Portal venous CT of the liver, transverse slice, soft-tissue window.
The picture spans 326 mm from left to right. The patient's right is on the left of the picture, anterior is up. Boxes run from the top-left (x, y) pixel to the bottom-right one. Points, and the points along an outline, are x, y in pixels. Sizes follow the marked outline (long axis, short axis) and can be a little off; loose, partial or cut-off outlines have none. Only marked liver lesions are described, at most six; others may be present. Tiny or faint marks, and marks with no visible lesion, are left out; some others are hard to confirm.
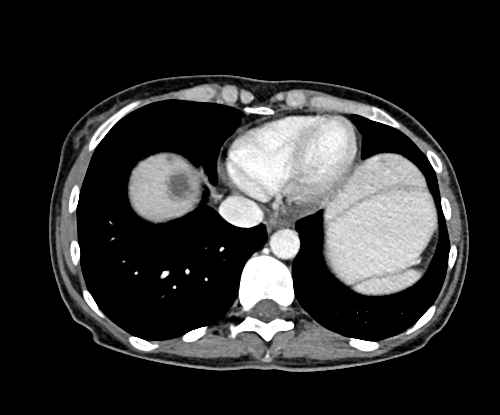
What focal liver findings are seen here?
There is a round hypoattenuating focal lesion mainly in the right lobe, measuring about 2.0 x 1.9 cm.
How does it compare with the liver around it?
It measures about 25 HU against about 125 HU in the liver around it.
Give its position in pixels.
Position: (166, 171) to (193, 200).